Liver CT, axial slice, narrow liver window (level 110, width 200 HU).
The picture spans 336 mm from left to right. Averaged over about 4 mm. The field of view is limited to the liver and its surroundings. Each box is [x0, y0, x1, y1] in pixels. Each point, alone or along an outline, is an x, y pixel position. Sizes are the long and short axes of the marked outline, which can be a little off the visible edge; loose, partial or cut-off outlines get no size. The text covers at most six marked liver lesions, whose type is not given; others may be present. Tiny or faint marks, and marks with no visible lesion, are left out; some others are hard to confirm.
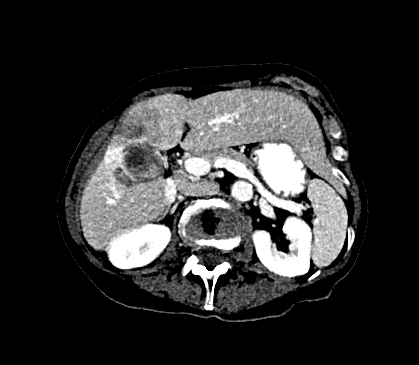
Findings: This slice shows a lobulated hypoattenuating mass lesion in the liver, about 65 x 35 mm overall. Its attenuation is about 100 HU; the adjacent liver is about 140 HU. Its attenuation is heterogeneous, from about 45 to 135 HU. Its outline is notched, as when neighboring lesions touch. It lies within [115, 109, 163, 186].
IMPRESSION: Lobulated hypoattenuating mass lesion, 6.5 cm, in the liver.